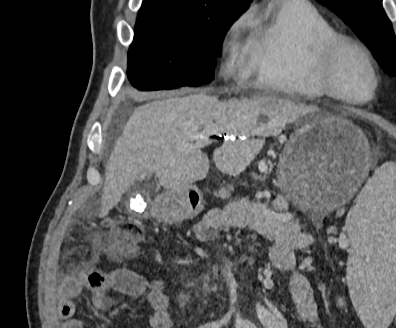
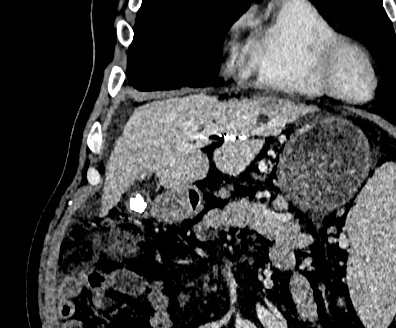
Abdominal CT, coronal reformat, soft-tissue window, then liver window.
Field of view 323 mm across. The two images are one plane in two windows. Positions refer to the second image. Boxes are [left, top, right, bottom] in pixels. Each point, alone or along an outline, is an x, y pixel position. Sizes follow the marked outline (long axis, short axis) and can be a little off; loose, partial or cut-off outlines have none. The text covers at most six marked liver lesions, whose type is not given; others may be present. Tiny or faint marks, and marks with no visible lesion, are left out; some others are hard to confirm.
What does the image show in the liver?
One marked liver lesion appears as two separate parts on this plane. (1a) Hypoattenuating part, in the liver, at (269, 103). (1b) 9 mm hypoattenuating part in the liver, outline 259,114 265,114 267,116 267,120 265,123 259,123 257,119 257,116.
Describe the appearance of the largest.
Part 1a's attenuation is about 60 HU; the adjacent liver is about 80 HU.